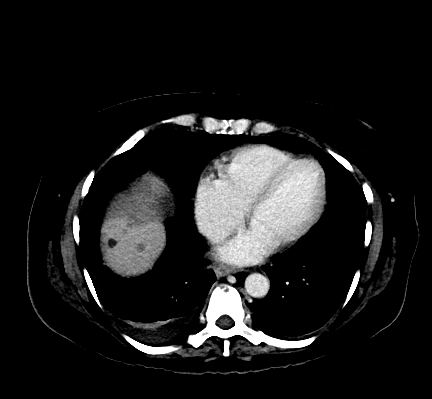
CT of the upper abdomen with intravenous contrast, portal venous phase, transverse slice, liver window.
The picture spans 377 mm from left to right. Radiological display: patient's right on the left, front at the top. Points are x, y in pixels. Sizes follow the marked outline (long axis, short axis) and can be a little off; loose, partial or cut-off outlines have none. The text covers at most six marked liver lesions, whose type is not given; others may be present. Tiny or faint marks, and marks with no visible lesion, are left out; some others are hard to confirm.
- Findings: This slice shows two marked liver lesions. (1) 8 mm hypoattenuating focal lesion in the right liver lobe, at (111, 242). (2) 6 mm hypoattenuating focal lesion in the right hepatic lobe, at (140, 247). Both are too small to characterize.
- Impression: Two liver lesions in the right lobe, the largest 8 mm on this slice.